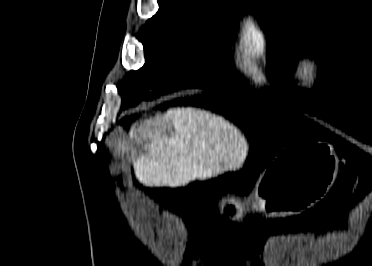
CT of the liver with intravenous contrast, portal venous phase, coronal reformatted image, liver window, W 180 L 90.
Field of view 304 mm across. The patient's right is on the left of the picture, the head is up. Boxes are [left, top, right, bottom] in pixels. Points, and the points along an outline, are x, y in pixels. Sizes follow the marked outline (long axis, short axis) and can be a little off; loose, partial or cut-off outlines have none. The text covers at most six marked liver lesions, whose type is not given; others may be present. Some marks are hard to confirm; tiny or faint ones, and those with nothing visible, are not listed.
Findings: Two marked liver lesions are seen on this plane. (1) Hypoattenuating lesion in the liver, at (147, 131). (2) Hypoattenuating focal lesion, 10 x 7 mm, in the left lobe, within [217, 159, 226, 170]. Lesion 1's attenuation is about 90 HU; the adjacent liver is about 120 HU. It may consist of adjoining lesions.
Impression: Multiple liver lesions.